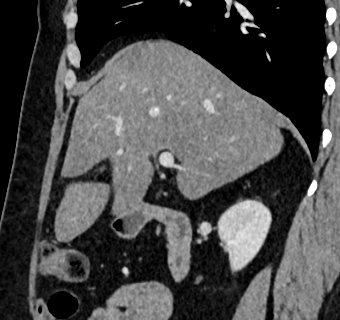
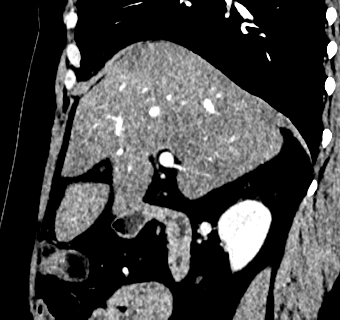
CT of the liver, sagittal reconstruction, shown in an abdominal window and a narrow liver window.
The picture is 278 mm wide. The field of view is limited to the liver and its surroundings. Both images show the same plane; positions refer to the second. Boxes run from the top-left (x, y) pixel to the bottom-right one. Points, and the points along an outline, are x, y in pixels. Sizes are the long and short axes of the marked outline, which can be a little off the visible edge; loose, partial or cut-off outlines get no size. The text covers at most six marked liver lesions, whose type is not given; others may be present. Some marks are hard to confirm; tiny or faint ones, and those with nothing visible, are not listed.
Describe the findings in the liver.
A slightly hypoattenuating focal lesion is seen in the liver.
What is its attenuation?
It measures about 50 HU against about 65 HU in the liver around it.
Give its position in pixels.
Position: (132, 61).